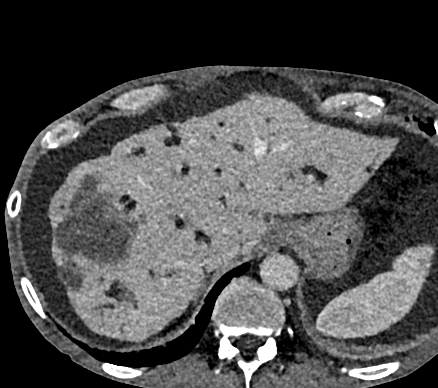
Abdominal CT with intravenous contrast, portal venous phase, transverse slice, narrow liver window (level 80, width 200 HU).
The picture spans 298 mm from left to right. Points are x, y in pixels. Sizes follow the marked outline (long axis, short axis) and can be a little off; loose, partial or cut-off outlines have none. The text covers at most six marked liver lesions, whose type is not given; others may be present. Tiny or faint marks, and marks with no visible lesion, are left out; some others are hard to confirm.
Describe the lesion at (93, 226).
Hypoattenuating, poorly enhancing mass lesion in the right hepatic lobe, about 6.3 x 6.1 cm. Its attenuation is about 45 HU; the adjacent liver is about 95 HU.
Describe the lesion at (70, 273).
Ovoid poorly enhancing, hypoattenuating lesion in the right liver lobe, posteriorly, about 2.0 x 1.5 cm. Its attenuation is about 45 HU; the adjacent liver is about 95 HU.